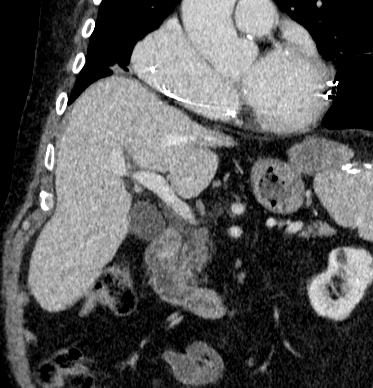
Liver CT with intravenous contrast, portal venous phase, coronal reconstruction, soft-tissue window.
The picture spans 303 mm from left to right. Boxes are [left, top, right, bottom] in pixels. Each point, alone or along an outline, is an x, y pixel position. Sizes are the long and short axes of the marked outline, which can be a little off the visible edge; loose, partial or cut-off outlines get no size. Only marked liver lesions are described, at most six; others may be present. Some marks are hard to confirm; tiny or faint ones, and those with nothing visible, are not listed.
This plane shows a poorly enhancing, hypoattenuating lesion in the left liver lobe, abutting the liver capsule. It measures about 50 HU against about 120 HU in the liver around it. Its outline is notched, as when neighboring lesions touch. Location on the image: (315, 156).